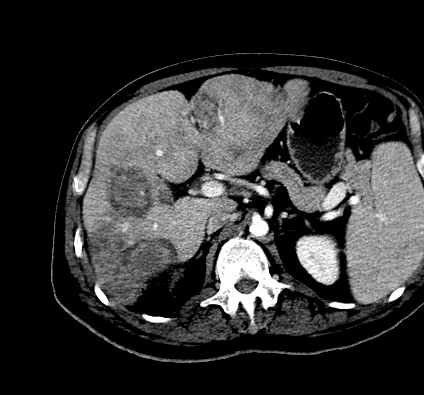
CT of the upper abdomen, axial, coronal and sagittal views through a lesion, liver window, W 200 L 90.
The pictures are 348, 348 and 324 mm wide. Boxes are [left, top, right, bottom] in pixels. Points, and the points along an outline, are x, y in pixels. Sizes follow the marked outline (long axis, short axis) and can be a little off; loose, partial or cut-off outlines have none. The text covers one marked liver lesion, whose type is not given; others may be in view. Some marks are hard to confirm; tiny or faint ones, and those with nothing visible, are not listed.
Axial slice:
There is an ovoid hypoattenuating lesion mainly in the left lobe, measuring about 34 by 24 mm. It measures about 80 HU against about 105 HU in the liver around it. Position: [191, 93, 219, 133].
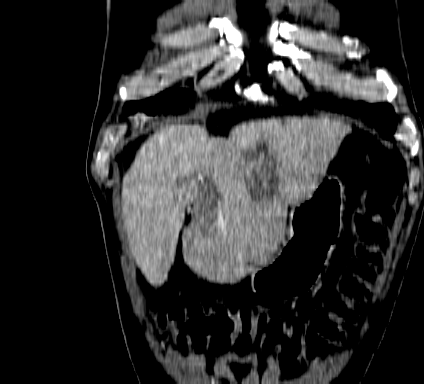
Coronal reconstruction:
48 by 23 mm. Location on the image: [192, 177, 220, 234].
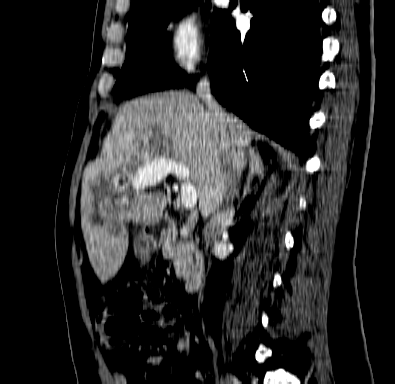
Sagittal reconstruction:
Position: (112, 206).
Impression: Ovoid hypoattenuating lesion mainly in the left lobe.